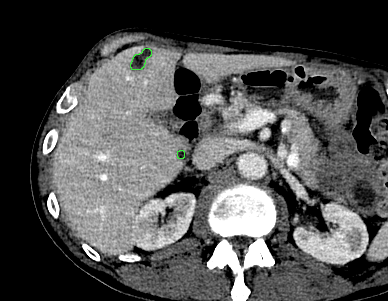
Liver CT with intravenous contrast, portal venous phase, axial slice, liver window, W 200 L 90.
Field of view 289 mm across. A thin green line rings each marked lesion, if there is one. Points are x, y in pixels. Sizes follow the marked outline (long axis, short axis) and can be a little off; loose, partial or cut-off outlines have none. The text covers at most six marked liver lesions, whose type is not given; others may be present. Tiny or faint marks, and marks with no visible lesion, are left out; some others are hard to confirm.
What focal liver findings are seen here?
Two focal liver lesions are marked on this slice. (1) 19 x 9 mm hypoattenuating focal lesion in the liver, at (138, 62). (2) Hypoattenuating focal lesion, 6 mm, in the right liver lobe, at (180, 154). At this size, lesion 2 is too small to characterize.
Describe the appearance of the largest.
Lesion 1 is hypoattenuating to the liver parenchyma by about 95 HU (20 versus 115 HU). It is well circumscribed.